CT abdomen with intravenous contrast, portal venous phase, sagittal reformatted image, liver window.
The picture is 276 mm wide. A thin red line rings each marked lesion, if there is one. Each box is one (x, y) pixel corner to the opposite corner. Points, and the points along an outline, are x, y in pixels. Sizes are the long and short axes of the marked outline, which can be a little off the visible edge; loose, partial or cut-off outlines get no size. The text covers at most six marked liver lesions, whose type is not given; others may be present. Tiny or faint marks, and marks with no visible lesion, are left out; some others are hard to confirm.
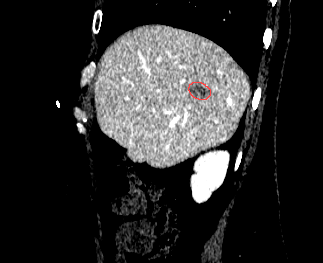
Ovoid hypoattenuating lesion in the right lobe, about 18 by 13 mm. It is hypoattenuating to the liver parenchyma by about 45 HU (90 versus 135 HU).